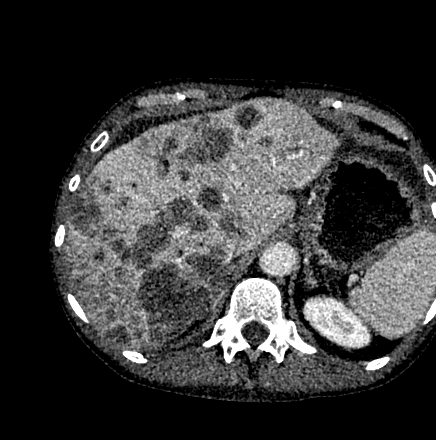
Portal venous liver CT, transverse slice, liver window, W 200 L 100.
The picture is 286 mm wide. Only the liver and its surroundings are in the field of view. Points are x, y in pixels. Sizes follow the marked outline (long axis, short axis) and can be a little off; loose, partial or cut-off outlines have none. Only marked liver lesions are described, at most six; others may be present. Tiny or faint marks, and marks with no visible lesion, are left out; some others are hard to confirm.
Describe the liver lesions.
There are at least six marked areas on this slice; they are parts of at least three liver lesions. (1a) Large hypoattenuating part, mostly in the right hepatic lobe, at (170, 298). (1b) Large hypoattenuating part in the liver, at (200, 141). (2a) 19 x 16 mm hypoattenuating, poorly enhancing part in the left hepatic lobe, at (247, 117). (1c) Rounded hypoattenuating part, 10 x 9 mm, in the right liver lobe, at (105, 186). (3) Hypoattenuating focal lesion, in the right liver lobe, at (99, 255). It is larger on the slices below. (2b) Hypoattenuating part, 7 mm, in the left hepatic lobe, at (266, 141).
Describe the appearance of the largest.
Part 1a measures about 60 HU against about 110 HU in the liver around it. It enhances only in part, measuring from about 30 to 100 HU. Its outline is notched, as when neighboring lesions touch.